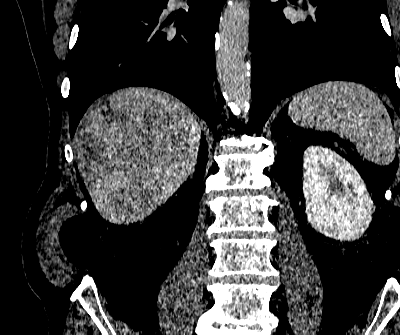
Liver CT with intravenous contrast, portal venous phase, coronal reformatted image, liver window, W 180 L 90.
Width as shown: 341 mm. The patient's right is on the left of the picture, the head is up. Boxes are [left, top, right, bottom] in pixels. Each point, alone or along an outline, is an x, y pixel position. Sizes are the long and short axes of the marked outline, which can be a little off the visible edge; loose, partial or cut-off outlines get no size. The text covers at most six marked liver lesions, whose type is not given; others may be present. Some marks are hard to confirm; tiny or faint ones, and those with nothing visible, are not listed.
Description: There is a large mass lesion in the right hepatic lobe. It lies at (138, 143).
Impression: Large mass lesion in the right hepatic lobe on this plane.